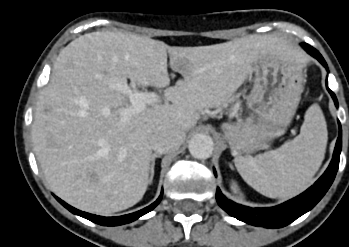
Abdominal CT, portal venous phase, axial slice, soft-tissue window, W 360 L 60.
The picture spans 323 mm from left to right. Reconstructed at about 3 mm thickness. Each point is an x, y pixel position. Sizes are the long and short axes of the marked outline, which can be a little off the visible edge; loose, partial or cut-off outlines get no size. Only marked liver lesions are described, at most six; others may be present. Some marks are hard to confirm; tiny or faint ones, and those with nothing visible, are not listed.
This slice shows at least four marked liver lesions. (1) 2.1 x 1.6 cm hypoattenuating lesion in the left liver lobe, abutting the liver capsule, at (182, 65). (2) 1.1 x 0.9 cm oval hypoattenuating lesion in the right lobe, at (50, 140). (3) Hypoattenuating lesion, 1.1 x 0.9 cm, in the right lobe, posteriorly, at (93, 177). (4) 0.8 cm hypoattenuating lesion in the right liver lobe, at (47, 109). Lesion 4 is too small to characterize. Lesion 1 is hypoattenuating to the liver parenchyma by about 30 HU (80 versus 110 HU).